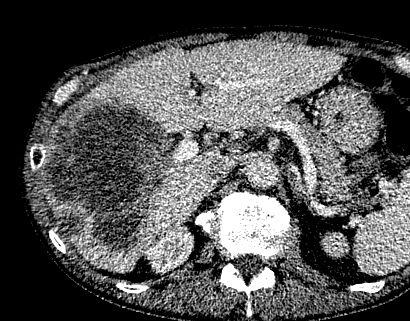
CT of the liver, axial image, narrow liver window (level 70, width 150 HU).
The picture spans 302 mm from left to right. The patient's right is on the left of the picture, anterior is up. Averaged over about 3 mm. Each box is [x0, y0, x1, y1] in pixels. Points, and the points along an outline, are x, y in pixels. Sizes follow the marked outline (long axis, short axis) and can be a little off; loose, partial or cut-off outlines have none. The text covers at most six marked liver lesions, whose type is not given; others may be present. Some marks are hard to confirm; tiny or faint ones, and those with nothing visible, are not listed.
One marked liver lesion appears as two separate parts on this slice. (1a) Hypoattenuating part, 110 by 99 mm, in the right lobe, outline 112,102 134,108 156,122 167,142 162,182 149,197 138,239 125,249 112,249 99,241 92,234 92,217 81,205 58,202 35,179 54,149 54,138 70,112 81,112 92,104. (1b) Hypoattenuating part in the right hepatic lobe, toward the back, at (71, 225). Part 1a measures about 35 HU against about 85 HU in the liver around it.